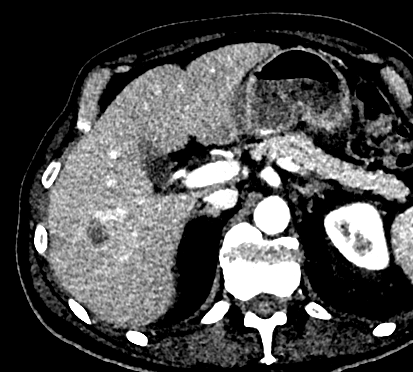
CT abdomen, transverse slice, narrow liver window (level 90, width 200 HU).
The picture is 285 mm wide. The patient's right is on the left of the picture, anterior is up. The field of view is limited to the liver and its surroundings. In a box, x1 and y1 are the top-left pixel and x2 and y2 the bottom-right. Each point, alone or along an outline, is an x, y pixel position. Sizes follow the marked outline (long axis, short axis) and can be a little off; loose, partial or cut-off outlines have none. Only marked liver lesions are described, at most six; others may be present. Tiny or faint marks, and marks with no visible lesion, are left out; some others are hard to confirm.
FINDINGS: A round hypoattenuating lesion is seen in the right lobe; it measures about 16 by 14 mm on this slice. Its attenuation is about 60 HU; the adjacent liver is about 120 HU. Its margin is well defined. It lies within x1=87 y1=224 x2=107 y2=244.
Impression: Round hypoattenuating lesion in the right lobe, up to 1.6 cm here.